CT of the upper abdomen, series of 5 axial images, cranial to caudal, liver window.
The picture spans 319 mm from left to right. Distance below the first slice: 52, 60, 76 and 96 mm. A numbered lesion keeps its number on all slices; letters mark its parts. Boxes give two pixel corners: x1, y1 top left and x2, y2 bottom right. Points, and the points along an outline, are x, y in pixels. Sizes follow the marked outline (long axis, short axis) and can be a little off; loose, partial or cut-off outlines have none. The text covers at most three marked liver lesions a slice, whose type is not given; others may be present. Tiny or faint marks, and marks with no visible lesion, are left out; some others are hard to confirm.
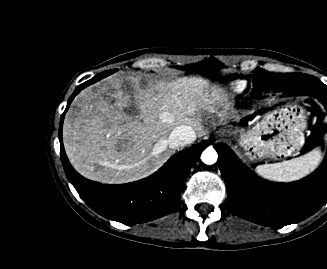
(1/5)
There are at least three marked areas on this slice; they are parts of at least two liver lesions. (1a) Hypoattenuating part, mostly in the right hepatic lobe, at (121, 99). (1b) Hypoattenuating part, 18 by 14 mm, in the right lobe, within x1=115 y1=136 x2=131 y2=152. (2) 6 mm hypoattenuating focal lesion in the right hepatic lobe, toward the back, within x1=96 y1=165 x2=101 y2=169. At this size, lesion 2 is too small to characterize. Part 1a is hypoattenuating to the liver parenchyma by about 20 HU (80 versus 100 HU). It may consist of adjoining lesions.
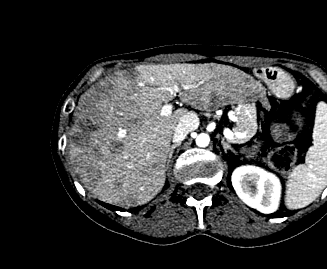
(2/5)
There are five marked areas on this slice; they are parts of three liver lesions. (1a) Large hypoattenuating part in the right lobe, at (93, 122). (3) Lobulated hypoattenuating lesion in the liver, at (198, 99). It is larger on the slices above. (4) Hypoattenuating focal lesion in the right lobe, toward the back, subcapsular, at (131, 201). Part 1a's attenuation is about 80 HU; the adjacent liver is about 105 HU. It could be a cluster of lesions or two adjacent lesions that have merged.
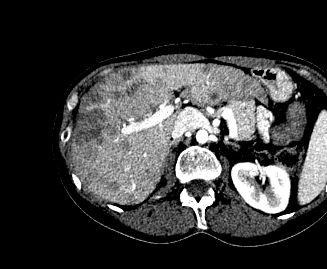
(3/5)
There are at least seven marked areas on this slice; they are parts of at least four liver lesions. (1a) Large hypoattenuating part in the right liver lobe, at (94, 127). (1b) Hypoattenuating part, 13 by 10 mm, in the right hepatic lobe, within x1=117 y1=140 x2=129 y2=150. (1c) 11 by 11 mm rounded hypoattenuating part in the liver, within x1=121 y1=70 x2=132 y2=80. Part 1a is hypoattenuating to the liver parenchyma by about 35 HU (70 versus 105 HU). It may consist of adjoining lesions.
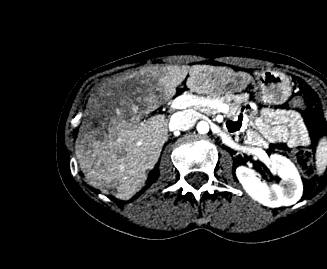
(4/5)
This slice shows at least three marked areas, which belong to at least two liver lesions. (1a) 103 by 49 mm hypoattenuating part mainly in the right lobe, outline 144,74 158,79 165,90 165,99 147,111 137,113 134,117 134,122 122,130 115,141 95,141 93,143 94,149 92,154 86,155 80,146 81,135 79,130 97,88 109,81 118,82. (5) Round hypoattenuating lesion, 11 by 9 mm, in the right hepatic lobe, within x1=116 y1=148 x2=126 y2=157. (1b) Hypoattenuating part in the right lobe, posteriorly, at (114, 184). Part 1a measures about 65 HU against about 105 HU in the liver around it.
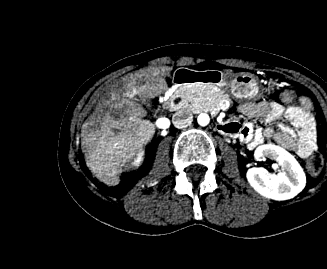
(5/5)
This slice shows two marked areas that join into one lesion outside it. (1a) Hypoattenuating part, in the right hepatic lobe, anteriorly, at (112, 105). It is larger on the slices above. (1b) Part in the liver, at (144, 89). It is larger on the slices above. Part 1a is hypoattenuating to the liver parenchyma by about 25 HU (70 versus 95 HU).
Impression: Marked liver lesions in both lobes, with areas that join one another between slices.